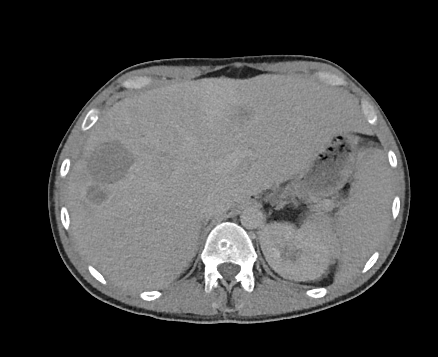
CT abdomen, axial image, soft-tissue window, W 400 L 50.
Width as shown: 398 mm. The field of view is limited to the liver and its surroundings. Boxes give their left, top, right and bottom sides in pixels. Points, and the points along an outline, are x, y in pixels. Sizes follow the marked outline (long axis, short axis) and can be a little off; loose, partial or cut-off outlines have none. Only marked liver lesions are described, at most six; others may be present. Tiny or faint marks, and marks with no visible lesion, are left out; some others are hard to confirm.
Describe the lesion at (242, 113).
Hypoattenuating lesion in the left liver lobe. It is larger on the slices above. It measures about 50 HU against about 80 HU in the liver around it.
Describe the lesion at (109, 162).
Large lobulated hypoattenuating mass in the right hepatic lobe. This slice passes near its lower end. It measures about 45 HU against about 80 HU in the liver around it. Its outline is notched, as when neighboring lesions touch.